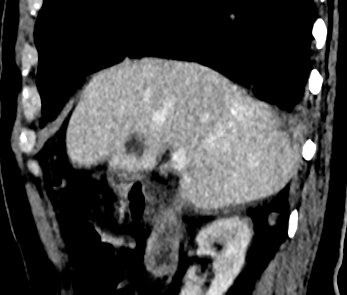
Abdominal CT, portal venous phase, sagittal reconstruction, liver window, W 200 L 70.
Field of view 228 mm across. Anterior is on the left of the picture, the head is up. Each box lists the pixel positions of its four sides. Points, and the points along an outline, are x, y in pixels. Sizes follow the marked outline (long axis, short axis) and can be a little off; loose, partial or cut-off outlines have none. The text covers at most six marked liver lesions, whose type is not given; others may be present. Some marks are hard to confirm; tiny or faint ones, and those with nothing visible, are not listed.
Description: This plane shows a hypoattenuating lesion in the right lobe, about 1.7 x 1.4 cm. Its attenuation is about 30 HU; the adjacent liver is about 100 HU. It lies within left=125, top=132, right=145, bottom=157.
Impression: Hypoattenuating lesion, 1.7 cm, in the right lobe.